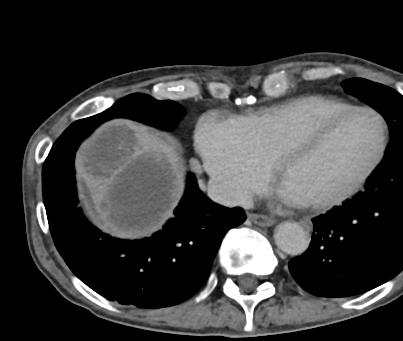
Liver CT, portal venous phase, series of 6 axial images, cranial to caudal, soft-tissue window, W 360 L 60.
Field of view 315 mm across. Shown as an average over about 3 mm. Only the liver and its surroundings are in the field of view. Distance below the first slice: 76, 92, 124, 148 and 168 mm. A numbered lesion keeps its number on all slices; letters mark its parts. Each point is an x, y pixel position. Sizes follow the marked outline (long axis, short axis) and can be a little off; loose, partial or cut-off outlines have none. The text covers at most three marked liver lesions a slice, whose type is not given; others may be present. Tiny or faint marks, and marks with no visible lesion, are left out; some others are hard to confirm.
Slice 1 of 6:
(1) There is a hypoattenuating lesion mostly in the right hepatic lobe, abutting the liver capsule, measuring about 88 by 65 mm. It measures about 30 HU against about 95 HU in the liver around it.
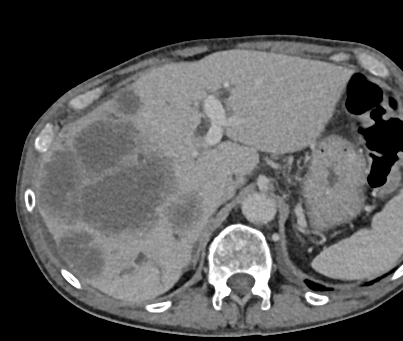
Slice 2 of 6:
One marked liver lesion appears as two separate parts on this slice. (1a) Lobulated poorly enhancing, hypoattenuating part mostly in the right hepatic lobe, 132 by 115 mm overall, at (105, 179). (1b) Oval hypoattenuating, poorly enhancing part, 42 by 29 mm, in the right lobe, toward the back, at (77, 249). Part 1a is hypoattenuating to the liver parenchyma by about 50 HU (35 versus 85 HU). It could be a cluster of lesions or two adjacent lesions that have merged.
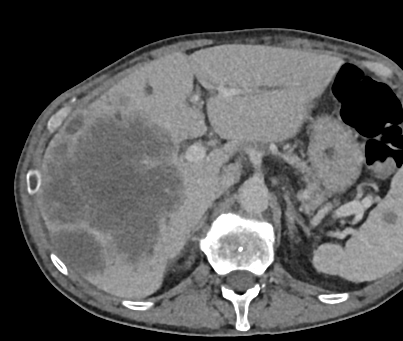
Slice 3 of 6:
This slice shows at least two marked liver lesions. (1) Poorly enhancing, hypoattenuating mass, 135 by 110 mm, mostly in the right hepatic lobe, at (115, 176). (2) 8 mm hypoattenuating lesion in the liver, at (148, 89). Lesion 1's attenuation is about 35 HU; the adjacent liver is about 90 HU.
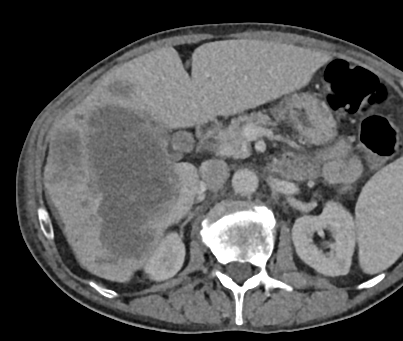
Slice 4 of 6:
This slice shows three marked areas, which belong to two liver lesions. (1a) Lobulated hypoattenuating, poorly enhancing part mainly in the right lobe, 125 by 98 mm overall, at (122, 152). (3) Oval poorly enhancing, hypoattenuating lesion in the right hepatic lobe, anteriorly, at (119, 88). It is larger on the slices below. (1b) Hypoattenuating part, 7 mm, in the right liver lobe, at (86, 202). Part 1a's attenuation is about 35 HU; the adjacent liver is about 85 HU. It may consist of adjoining lesions.
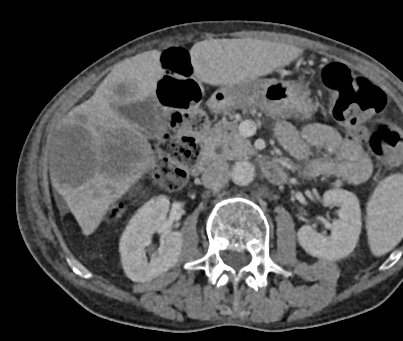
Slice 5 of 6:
At least two marked liver lesions are seen on this slice. (1) Large hypoattenuating, poorly enhancing mass in the right liver lobe, at (73, 153). It is larger on the slices above. (3) Hypoattenuating, poorly enhancing focal lesion, in the right hepatic lobe, anteriorly, at (123, 90). It is larger on the slices above. Lesion 1's attenuation is about 35 HU; the adjacent liver is about 80 HU.
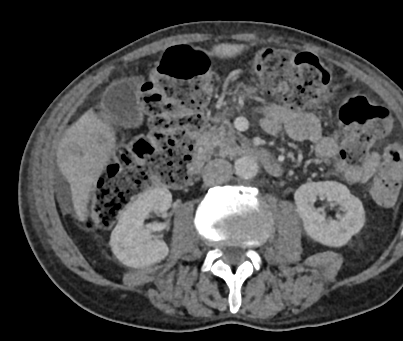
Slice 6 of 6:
(1) A hypoattenuating focal lesion is seen in the right liver lobe. It is larger on the slices above. Its attenuation is about 55 HU; the adjacent liver is about 80 HU. Position: (75, 151).
IMPRESSION: Three marked liver lesions are seen on these slices.